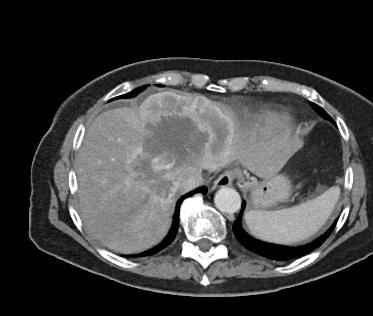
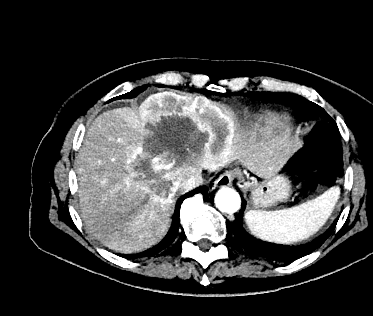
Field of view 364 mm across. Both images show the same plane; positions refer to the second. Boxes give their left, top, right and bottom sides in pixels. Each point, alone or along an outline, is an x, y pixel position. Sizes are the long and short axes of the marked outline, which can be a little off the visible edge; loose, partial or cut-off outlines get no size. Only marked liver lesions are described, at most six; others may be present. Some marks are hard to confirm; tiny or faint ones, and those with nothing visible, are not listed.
CT of the upper abdomen, axial image, shown in an abdominal window and a narrow liver window.
There is a large hypoattenuating lesion in the liver. It measures about 60 HU against about 85 HU in the liver around it. It is heterogeneous, ranging from about 25 to 115 HU. It may consist of adjoining lesions. Location on the image: (181, 133).